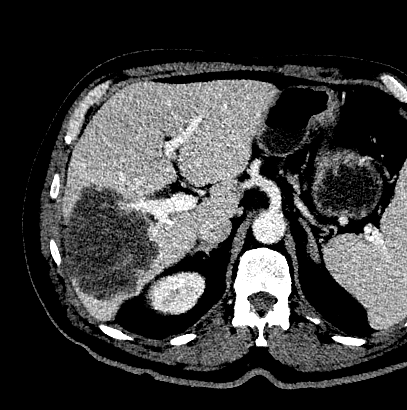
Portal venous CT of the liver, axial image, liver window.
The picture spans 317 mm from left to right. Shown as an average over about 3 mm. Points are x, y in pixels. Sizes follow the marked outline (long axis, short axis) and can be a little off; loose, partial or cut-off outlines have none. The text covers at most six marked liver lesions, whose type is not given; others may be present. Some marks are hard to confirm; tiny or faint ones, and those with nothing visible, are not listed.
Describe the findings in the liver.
Hypoattenuating lesion in the right hepatic lobe, about 90 by 74 mm.
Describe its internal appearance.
Its attenuation is about 30 HU; the adjacent liver is about 95 HU.